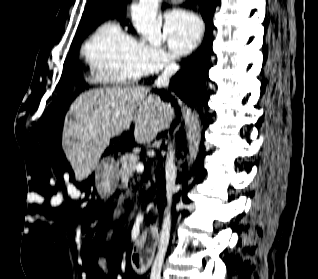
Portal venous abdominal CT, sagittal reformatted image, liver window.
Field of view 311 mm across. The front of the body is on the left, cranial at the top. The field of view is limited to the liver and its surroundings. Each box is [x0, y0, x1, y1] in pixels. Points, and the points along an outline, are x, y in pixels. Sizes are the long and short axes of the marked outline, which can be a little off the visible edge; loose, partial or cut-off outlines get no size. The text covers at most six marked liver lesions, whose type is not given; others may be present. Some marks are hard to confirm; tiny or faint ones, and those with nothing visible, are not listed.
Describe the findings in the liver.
Two focal liver lesions are marked on this plane. (1) Slightly hypoattenuating lesion, in the left hepatic lobe, at (71, 140). This plane passes near its edge. (2) Hypoattenuating lesion, 0.9 x 0.7 cm, in the left lobe, outline 68,115 74,115 75,120 69,120. At this size, lesion 2 is too small to characterize.
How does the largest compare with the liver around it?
Lesion 1's attenuation is about 65 HU; the adjacent liver is about 80 HU.